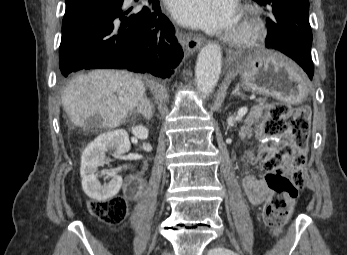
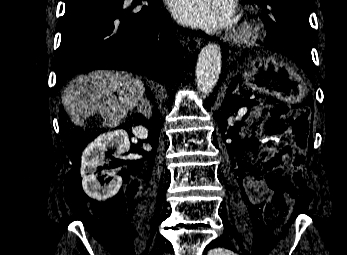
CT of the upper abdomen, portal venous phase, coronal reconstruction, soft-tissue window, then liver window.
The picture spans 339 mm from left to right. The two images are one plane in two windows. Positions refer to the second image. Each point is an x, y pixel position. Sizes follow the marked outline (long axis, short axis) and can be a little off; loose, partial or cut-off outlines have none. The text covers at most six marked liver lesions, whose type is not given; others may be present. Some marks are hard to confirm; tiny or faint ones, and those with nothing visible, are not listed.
There is an ovoid hypoattenuating, poorly enhancing lesion in the right hepatic lobe, measuring about 19 x 14 mm. Its attenuation is about 35 HU; the adjacent liver is about 100 HU.